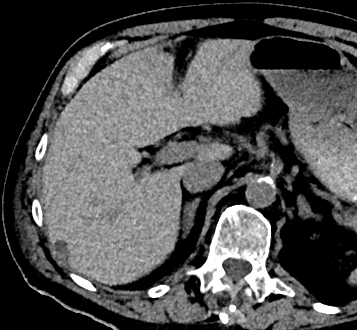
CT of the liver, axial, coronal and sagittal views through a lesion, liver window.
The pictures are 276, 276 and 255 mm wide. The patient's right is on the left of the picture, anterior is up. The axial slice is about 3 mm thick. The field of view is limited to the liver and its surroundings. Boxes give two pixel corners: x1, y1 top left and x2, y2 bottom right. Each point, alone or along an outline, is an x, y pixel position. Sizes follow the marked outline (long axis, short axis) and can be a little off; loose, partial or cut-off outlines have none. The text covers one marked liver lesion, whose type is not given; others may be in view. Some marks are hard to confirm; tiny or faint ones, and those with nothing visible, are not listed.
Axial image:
A hypoattenuating lesion is seen in the right hepatic lobe, posteriorly. It measures about 15 HU against about 60 HU in the liver around it. Location on the image: (60, 247).
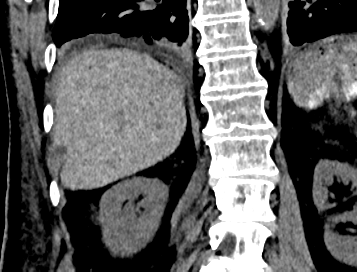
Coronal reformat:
11 x 10 mm. It lies within x1=54 y1=145 x2=67 y2=157.
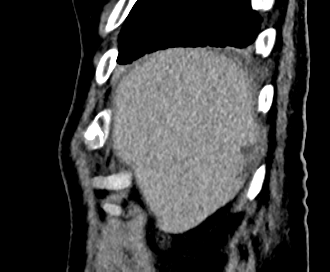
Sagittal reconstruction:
12 x 10 mm. Its bounding box is x1=240 y1=145 x2=255 y2=157.
Impression: Hypoattenuating lesion in the right hepatic lobe.